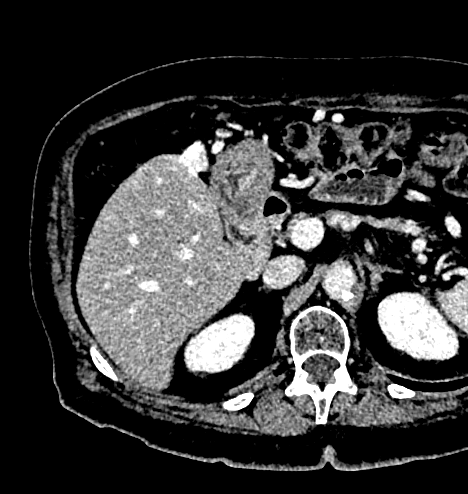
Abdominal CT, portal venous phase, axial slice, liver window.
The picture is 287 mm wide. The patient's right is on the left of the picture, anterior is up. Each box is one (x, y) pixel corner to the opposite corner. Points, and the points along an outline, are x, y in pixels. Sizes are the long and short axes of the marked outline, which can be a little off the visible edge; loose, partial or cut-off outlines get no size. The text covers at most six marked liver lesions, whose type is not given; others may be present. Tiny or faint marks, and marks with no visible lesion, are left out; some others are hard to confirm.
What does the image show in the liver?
There is a hyperattenuating lesion in the liver. This slice passes near its lower end.
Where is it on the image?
Position: (194, 154).